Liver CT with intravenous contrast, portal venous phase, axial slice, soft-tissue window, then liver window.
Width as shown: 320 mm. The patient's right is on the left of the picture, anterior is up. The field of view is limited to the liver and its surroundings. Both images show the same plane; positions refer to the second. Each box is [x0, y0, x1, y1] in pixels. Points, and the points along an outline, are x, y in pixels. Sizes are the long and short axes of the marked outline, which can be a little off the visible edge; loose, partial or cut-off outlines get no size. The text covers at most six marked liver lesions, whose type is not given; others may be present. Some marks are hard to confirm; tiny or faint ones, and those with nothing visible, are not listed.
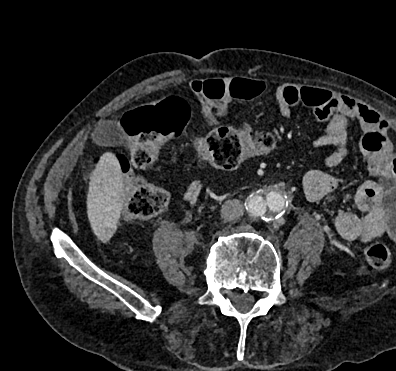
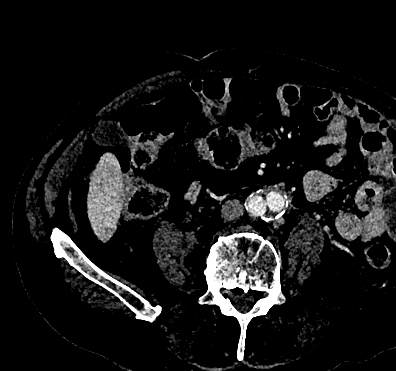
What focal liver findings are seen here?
Hypoattenuating lesion in the right lobe.
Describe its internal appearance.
It measures about 80 HU against about 100 HU in the liver around it.
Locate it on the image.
It lies at (106, 233).